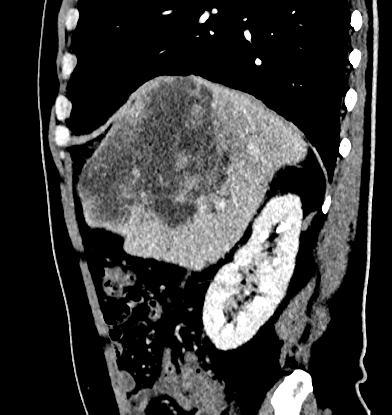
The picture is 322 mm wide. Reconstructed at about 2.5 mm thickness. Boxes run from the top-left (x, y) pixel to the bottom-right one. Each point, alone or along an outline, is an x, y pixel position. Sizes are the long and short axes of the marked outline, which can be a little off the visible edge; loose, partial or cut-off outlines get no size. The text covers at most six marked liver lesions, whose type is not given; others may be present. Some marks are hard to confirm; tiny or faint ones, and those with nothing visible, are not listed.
Portal venous abdominal CT, sagittal reconstruction, liver window.
Findings: Large hypoattenuating, poorly enhancing lesion mostly in the right hepatic lobe. It measures about 40 HU against about 80 HU in the liver around it. It lies at (171, 151).
Conclusion: Large hypoattenuating, poorly enhancing lesion mostly in the right hepatic lobe.